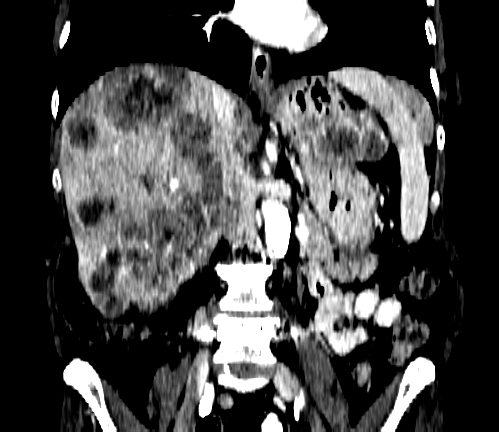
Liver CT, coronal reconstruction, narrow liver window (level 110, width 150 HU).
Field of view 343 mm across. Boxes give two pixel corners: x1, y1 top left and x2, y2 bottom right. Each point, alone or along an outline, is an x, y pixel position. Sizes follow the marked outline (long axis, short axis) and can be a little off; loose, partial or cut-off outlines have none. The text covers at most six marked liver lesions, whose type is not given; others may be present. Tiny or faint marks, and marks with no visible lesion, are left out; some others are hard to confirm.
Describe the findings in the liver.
There are at least four marked areas on this plane; they are parts of at least three liver lesions. (1a) Large hypoattenuating part mainly in the right lobe, at (173, 238). (2) 2.6 x 2.1 cm hypoattenuating lesion in the right liver lobe, within x1=66 y1=118 x2=98 y2=152. (3) 2.8 x 2.1 cm hypoattenuating lesion in the right liver lobe, within x1=78 y1=196 x2=116 y2=226. (1b) Hypoattenuating part, 1.2 x 0.9 cm, in the right lobe, within x1=140 y1=175 x2=152 y2=191.
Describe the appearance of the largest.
Part 1a is hypoattenuating to the liver parenchyma by about 45 HU (85 versus 130 HU). It is heterogeneous, ranging from about 50 to 120 HU. It could be a cluster of lesions or two adjacent lesions that have merged.